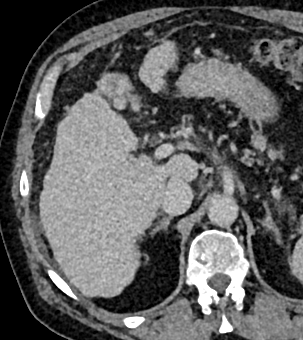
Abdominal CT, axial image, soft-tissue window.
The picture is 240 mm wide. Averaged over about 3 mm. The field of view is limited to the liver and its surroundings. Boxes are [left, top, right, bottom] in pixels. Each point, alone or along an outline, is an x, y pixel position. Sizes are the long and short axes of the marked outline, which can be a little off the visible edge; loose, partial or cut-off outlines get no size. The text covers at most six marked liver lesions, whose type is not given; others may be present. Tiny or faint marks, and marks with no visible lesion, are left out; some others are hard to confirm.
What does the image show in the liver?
A rounded hypoattenuating focal lesion is seen in the liver; it measures about 22 x 19 mm on this slice.
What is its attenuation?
It is hypoattenuating to the liver parenchyma by about 25 HU (80 versus 105 HU). Its attenuation is heterogeneous, from about 50 to 115 HU.
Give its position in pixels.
Its outline runs through 108,73 116,73 119,76 121,76 126,83 125,88 121,92 112,96 105,95 100,90 100,80.